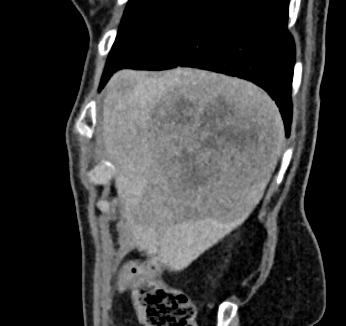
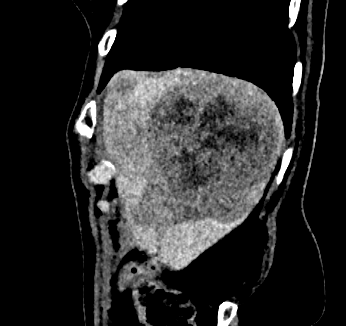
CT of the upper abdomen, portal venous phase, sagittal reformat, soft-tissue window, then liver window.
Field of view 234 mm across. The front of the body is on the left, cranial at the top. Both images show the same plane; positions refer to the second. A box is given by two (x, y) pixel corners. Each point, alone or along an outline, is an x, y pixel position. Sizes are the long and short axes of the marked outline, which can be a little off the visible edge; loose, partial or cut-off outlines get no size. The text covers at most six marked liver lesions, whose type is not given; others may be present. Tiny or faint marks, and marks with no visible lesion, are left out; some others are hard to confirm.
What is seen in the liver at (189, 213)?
Hypoattenuating, poorly enhancing lesion in the right liver lobe. It is hypoattenuating to the liver parenchyma by about 35 HU (55 versus 90 HU).
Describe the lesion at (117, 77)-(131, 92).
Round hypoattenuating focal lesion in the right liver lobe, about 1.2 x 1.0 cm. It is hypoattenuating to the liver parenchyma by about 25 HU (75 versus 100 HU).
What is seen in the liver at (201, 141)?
Large hypoattenuating lesion in the right liver lobe. Its attenuation is about 55 HU; the adjacent liver is about 90 HU. It enhances only in part, measuring from about 25 to 80 HU.